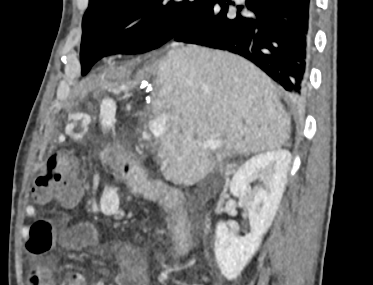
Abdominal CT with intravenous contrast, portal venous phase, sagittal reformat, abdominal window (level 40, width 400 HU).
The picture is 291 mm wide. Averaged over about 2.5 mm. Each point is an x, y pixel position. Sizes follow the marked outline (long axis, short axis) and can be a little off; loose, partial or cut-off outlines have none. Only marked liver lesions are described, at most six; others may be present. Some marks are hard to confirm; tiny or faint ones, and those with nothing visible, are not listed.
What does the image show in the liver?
No liver lesion is outlined on this plane. The liver measures about 110 HU.